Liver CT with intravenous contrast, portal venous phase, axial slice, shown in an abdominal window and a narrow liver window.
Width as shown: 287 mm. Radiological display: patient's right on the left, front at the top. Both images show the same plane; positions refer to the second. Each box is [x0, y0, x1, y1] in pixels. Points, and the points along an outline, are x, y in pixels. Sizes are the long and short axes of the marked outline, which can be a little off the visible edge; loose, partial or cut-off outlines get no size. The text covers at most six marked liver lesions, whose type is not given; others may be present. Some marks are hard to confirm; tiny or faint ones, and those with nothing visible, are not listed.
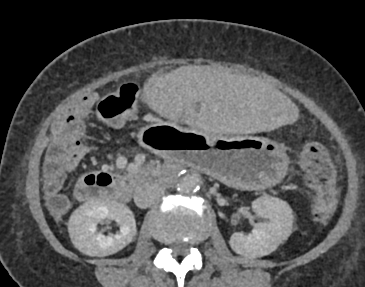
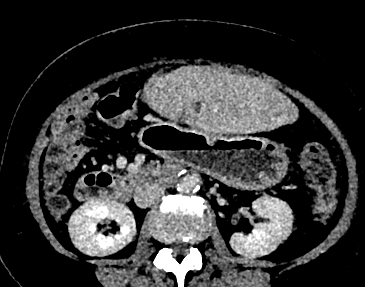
This slice shows a hypoattenuating lesion in the liver. It is larger on the slices below. Location on the image: (196, 106).